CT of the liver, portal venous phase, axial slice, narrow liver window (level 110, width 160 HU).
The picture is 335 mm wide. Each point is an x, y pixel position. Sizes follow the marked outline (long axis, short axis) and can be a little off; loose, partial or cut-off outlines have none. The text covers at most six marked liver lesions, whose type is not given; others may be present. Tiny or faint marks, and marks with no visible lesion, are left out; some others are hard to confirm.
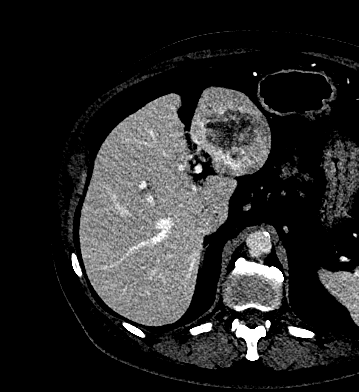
FINDINGS: Large hypoattenuating mass lesion in the left liver lobe, subcapsular. It measures about 85 HU against about 120 HU in the liver around it. It enhances unevenly, from about 45 to 130 HU. It lies at (245, 137).
Impression: Large hypoattenuating mass lesion in the left liver lobe on this slice.